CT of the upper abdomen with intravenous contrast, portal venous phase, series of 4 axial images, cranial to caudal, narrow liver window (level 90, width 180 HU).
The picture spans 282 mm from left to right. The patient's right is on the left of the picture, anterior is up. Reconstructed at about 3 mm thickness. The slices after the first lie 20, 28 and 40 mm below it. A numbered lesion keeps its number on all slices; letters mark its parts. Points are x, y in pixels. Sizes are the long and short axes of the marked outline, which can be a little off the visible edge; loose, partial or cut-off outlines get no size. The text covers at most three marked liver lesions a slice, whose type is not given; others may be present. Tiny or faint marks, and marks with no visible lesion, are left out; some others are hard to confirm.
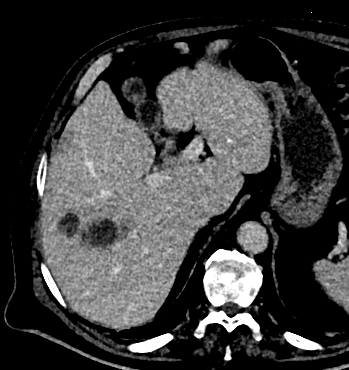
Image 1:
(1) This slice shows a lobulated hypoattenuating lesion in the right hepatic lobe. This slice passes near its upper end. It is hypoattenuating to the liver parenchyma by about 55 HU (40 versus 95 HU). It enhances only in part, measuring from about 20 to 75 HU. Position: (100, 233).
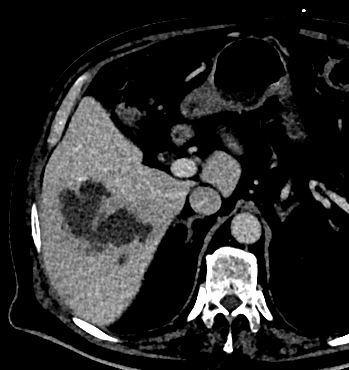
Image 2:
One marked liver lesion appears as two separate parts on this slice. (1a) 82 by 56 mm hypoattenuating part in the right hepatic lobe, at (85, 220). (1b) 10 by 6 mm hypoattenuating part in the right liver lobe, posteriorly, at (122, 259). Part 1a is hypoattenuating to the liver parenchyma by about 60 HU (35 versus 95 HU). It is partially enhancing, ranging from about 20 to 80 HU.
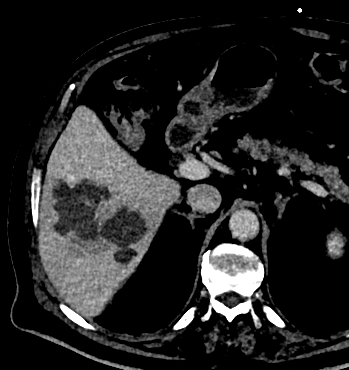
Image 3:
(1) This slice shows a large lobulated hypoattenuating lesion in the right lobe. It measures about 35 HU against about 95 HU in the liver around it. It enhances only in part, measuring from about 20 to 80 HU. It lies at (91, 227).
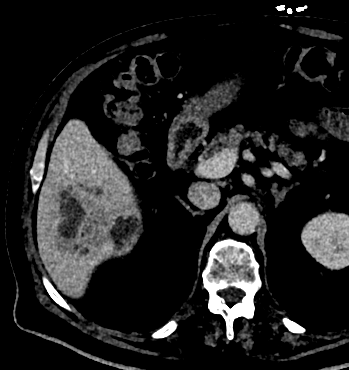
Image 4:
(1) A hypoattenuating lesion is seen in the right lobe; it measures about 73 by 56 mm overall on this slice. It is hypoattenuating to the liver parenchyma by about 30 HU (65 versus 95 HU). It is partially enhancing, ranging from about 20 to 90 HU.
Conclusion: Marked liver lesions in the right lobe, with areas that join one another between slices.